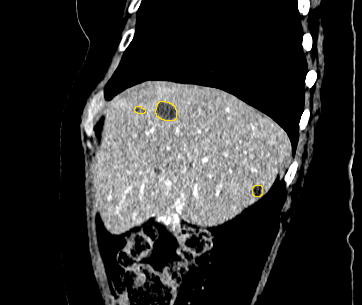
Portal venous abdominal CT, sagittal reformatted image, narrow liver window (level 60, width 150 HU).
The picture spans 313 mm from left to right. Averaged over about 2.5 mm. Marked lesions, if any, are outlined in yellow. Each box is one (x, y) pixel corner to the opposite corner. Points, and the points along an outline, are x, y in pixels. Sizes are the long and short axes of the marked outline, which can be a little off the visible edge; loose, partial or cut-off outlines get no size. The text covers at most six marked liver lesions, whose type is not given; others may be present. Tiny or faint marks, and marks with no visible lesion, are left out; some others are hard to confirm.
Three marked liver lesions are seen on this plane. (1) Hypoattenuating focal lesion, 19 x 15 mm, in the right hepatic lobe, at (166, 111). (2) 9 mm hypoattenuating focal lesion in the right liver lobe, posteriorly, at (257, 190). (3) Hypoattenuating lesion, 8 x 5 mm, in the right lobe, at (138, 109). Lesion 1's attenuation is about 30 HU; the adjacent liver is about 85 HU. It is well circumscribed.